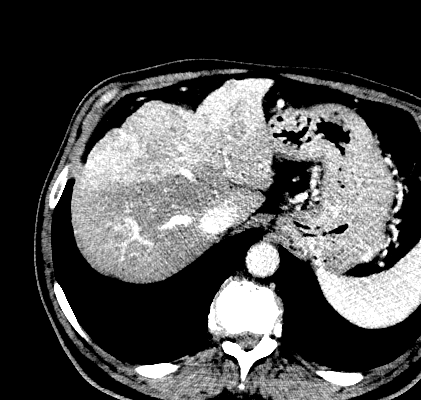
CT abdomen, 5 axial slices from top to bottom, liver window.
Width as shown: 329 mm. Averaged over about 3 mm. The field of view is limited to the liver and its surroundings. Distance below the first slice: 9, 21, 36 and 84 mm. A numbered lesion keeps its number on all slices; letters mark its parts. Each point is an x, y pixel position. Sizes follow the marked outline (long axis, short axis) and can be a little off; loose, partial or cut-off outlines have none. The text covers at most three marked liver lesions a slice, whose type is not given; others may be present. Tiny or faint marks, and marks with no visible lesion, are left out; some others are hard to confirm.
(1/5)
One marked liver lesion appears as two separate parts on this slice. (1a) Large part in the liver, at (159, 137). (1b) Part in the left liver lobe, at (236, 128). Part 1a may consist of adjoining lesions.
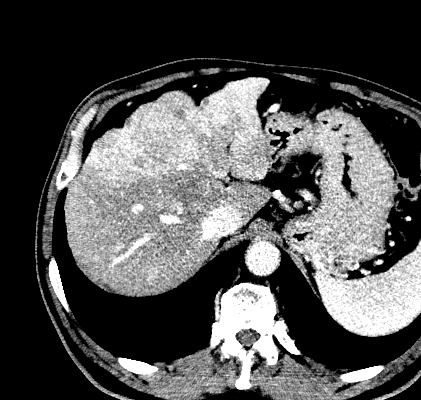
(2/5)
Two focal liver lesions are marked on this slice. (1) Large mass lesion, in the liver, at (159, 136). (2) Focal lesion, in the right hepatic lobe, toward the front, subcapsular, at (108, 140). Lesion 1's outline is notched, as when neighboring lesions touch.
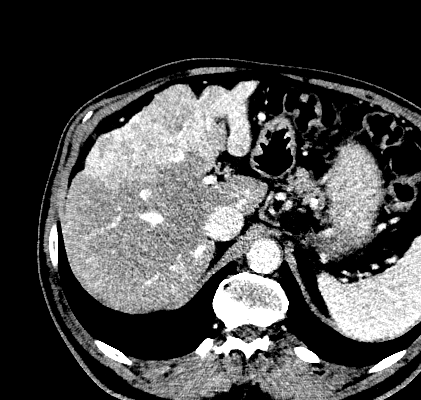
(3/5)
(1) There is an oval lesion in the left liver lobe, measuring about 18 by 13 mm. Position: (214, 134).
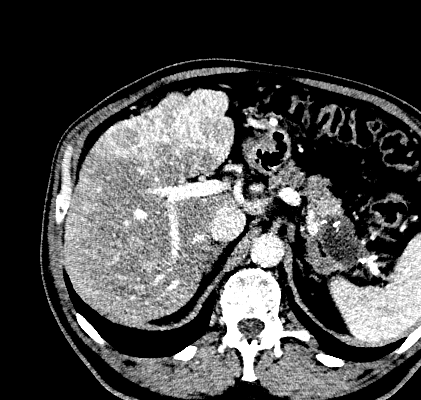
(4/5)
This slice shows three marked areas that join into one lesion outside it. (1a) Large part mainly in the right lobe, at (105, 166). (1b) Part, in the liver, subcapsular, at (175, 101). (1c) Part in the left hepatic lobe, at (215, 130).
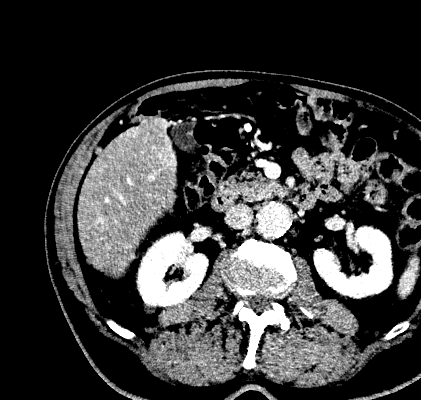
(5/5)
(3) There is a hyperattenuating lesion in the liver, abutting the liver capsule. Its attenuation is about 95 HU; the adjacent liver is about 75 HU. Position: (166, 155).
Conclusion: Three marked liver lesions are seen on these slices in both lobes.